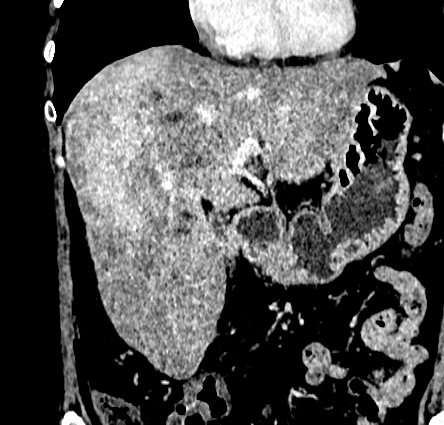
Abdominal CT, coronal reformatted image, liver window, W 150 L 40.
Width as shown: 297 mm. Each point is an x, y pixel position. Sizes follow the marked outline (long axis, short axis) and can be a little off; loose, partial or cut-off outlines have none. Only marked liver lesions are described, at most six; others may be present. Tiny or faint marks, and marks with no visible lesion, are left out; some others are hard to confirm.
There are at least seven marked areas on this plane; they are parts of at least two liver lesions. (1a) Large heterogeneous part, mostly in the right hepatic lobe, at (142, 261). (2) Large hypoattenuating lesion, in the liver, at (178, 142). (1b) Lobulated hypoattenuating part in the right hepatic lobe, abutting the liver capsule, at (76, 170). (1c) Hypoattenuating part, in the liver, at (160, 223). (1d) 1.6 x 0.9 cm hypoattenuating part in the liver, at (185, 217). (1e) Hypoattenuating part in the liver, at (148, 175). Part 1a could be a cluster of lesions or two adjacent lesions that have merged.